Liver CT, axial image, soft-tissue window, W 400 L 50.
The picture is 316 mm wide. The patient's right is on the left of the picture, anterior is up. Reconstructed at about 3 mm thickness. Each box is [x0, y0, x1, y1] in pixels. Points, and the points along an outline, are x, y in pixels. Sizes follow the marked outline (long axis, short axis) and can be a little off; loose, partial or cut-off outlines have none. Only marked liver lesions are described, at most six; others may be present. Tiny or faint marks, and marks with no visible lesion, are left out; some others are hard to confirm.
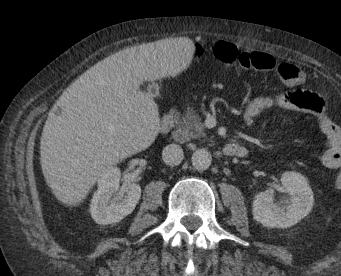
FINDINGS: A hypoattenuating lesion is seen in the right lobe; it measures about 9 mm on this slice. Its edge follows 57,106 61,107 62,109 62,112 59,115 56,115 54,113.
Impression: Hypoattenuating lesion, 9 mm, in the right lobe.